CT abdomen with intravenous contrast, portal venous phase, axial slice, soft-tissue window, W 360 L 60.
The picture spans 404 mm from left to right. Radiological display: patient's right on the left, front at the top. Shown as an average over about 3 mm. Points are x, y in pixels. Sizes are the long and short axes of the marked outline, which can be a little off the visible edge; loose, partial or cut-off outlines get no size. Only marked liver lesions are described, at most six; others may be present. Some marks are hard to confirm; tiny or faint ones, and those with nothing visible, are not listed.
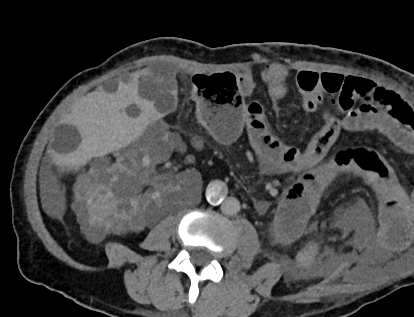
Description: This slice shows five marked areas, which belong to three liver lesions. (1a) Hypoattenuating part, mostly in the left hepatic lobe, abutting the liver capsule, at (162, 93). It is larger on the slices above. (2) Round hypoattenuating lesion, 32 by 30 mm, in the right hepatic lobe, at (66, 138). (1b) Ovoid hypoattenuating part in the left lobe, at (164, 69). This slice passes near its lower end. (1c) Lobulated hypoattenuating part in the liver, at (111, 85). This slice passes near its lower end. (3) Round hypoattenuating lesion, 16 by 14 mm, in the liver, at (133, 110). Part 1a's attenuation is about 15 HU; the adjacent liver is about 75 HU.
IMPRESSION: Multiple liver lesions in both lobes. All are hypoattenuating to the liver.